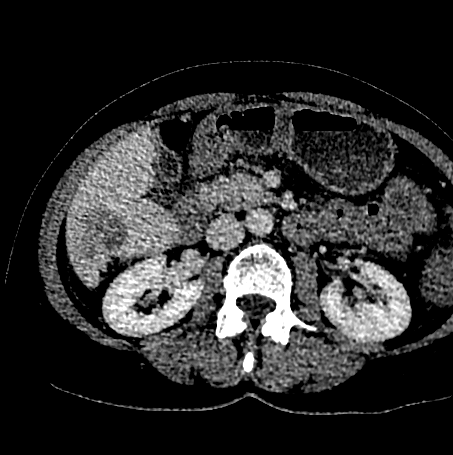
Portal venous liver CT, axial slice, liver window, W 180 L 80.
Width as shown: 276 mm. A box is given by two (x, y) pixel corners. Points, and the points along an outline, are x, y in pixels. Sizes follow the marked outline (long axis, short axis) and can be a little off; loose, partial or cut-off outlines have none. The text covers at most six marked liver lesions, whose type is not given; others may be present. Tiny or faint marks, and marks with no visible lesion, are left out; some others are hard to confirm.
- Findings: This slice shows a rounded hypoattenuating lesion in the right hepatic lobe. It is larger on the slices above.
- Appearance: It measures about 65 HU against about 95 HU in the liver around it.
- Position: It lies at (103, 231).
- Impression: Rounded hypoattenuating lesion in the right hepatic lobe on this slice.